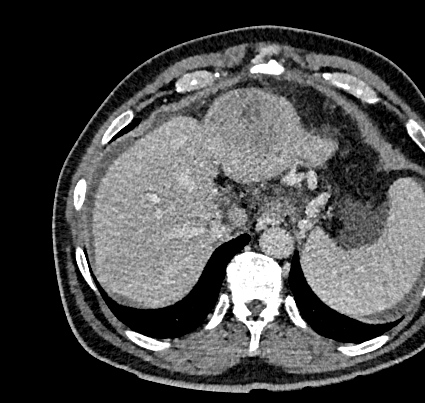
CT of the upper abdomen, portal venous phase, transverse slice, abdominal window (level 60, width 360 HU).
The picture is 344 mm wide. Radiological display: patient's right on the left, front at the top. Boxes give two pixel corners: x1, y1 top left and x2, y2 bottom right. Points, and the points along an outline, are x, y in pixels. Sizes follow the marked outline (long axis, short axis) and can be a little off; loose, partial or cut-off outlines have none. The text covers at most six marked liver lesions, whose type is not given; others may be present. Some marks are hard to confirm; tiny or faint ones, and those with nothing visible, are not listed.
On this image: There is a hypoattenuating lesion in the left lobe, subcapsular, measuring about 67 x 55 mm. Its attenuation is about 80 HU; the adjacent liver is about 100 HU. Its outline runs through 243,88 260,89 282,100 290,109 286,130 281,140 274,148 261,155 244,154 228,146 218,129 209,119 210,114 219,99 228,93.
Impression: Hypoattenuating lesion, 6.7 cm, in the left lobe.